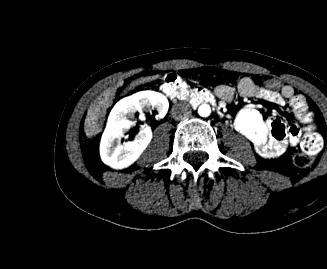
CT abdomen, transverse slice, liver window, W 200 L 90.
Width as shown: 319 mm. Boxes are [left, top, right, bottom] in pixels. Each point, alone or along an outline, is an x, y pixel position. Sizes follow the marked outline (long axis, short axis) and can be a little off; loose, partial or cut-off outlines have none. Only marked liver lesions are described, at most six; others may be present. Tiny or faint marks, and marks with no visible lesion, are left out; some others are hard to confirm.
A hypoattenuating lesion is seen in the right hepatic lobe. This slice passes near its lower end. Position: (102, 115).